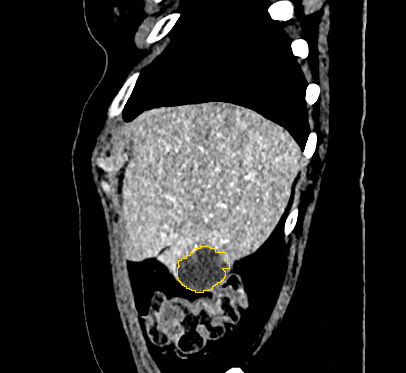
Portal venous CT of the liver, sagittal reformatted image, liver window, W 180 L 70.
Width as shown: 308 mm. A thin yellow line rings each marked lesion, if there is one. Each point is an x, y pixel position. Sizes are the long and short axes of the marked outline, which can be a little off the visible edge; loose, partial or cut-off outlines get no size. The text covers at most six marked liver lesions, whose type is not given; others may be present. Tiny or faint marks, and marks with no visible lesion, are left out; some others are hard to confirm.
- Findings: A hypoattenuating mass is seen in the right hepatic lobe, abutting the liver capsule; it measures about 4.0 x 3.2 cm on this plane.
- Appearance: It measures about 30 HU against about 105 HU in the liver around it.
- Impression: Hypoattenuating mass in the right hepatic lobe, 4.0 cm on this plane.